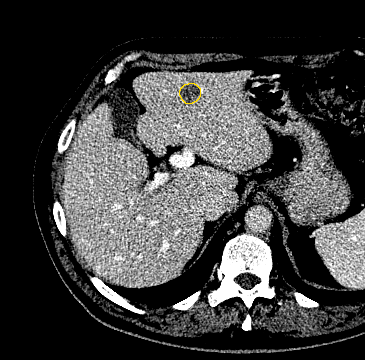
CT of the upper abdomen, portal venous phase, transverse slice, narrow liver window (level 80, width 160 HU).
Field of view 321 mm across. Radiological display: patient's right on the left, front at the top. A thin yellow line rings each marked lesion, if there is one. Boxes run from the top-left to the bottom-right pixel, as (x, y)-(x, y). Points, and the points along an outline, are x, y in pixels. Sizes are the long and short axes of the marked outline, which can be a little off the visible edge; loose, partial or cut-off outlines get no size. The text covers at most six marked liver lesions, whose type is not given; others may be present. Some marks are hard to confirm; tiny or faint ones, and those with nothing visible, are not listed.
Findings: A rounded hypoattenuating, poorly enhancing lesion is seen in the left lobe; it measures about 18 x 16 mm on this slice. It measures about 50 HU against about 95 HU in the liver around it.
Conclusion: Rounded hypoattenuating, poorly enhancing lesion, 1.8 cm, in the left lobe.